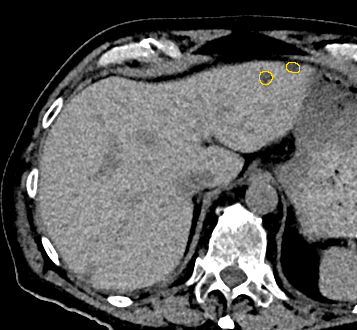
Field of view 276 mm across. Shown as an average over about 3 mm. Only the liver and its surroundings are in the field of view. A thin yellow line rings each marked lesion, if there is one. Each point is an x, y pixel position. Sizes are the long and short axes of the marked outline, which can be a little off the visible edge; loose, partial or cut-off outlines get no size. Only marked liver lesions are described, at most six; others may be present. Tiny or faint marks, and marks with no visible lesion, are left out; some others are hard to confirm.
Abdominal CT, axial image, liver window.
- Findings: Two focal liver lesions are marked on this slice. (1) 10 x 9 mm round hypoattenuating lesion in the left lobe, at (265, 77). (2) Oval hypoattenuating focal lesion, 10 x 7 mm, in the left lobe, subcapsular, at (293, 67).
- Appearance: Lesion 1 measures about 20 HU against about 65 HU in the liver around it.
- Impression: Two liver lesions in the left lobe, the largest 1.0 cm on this slice.